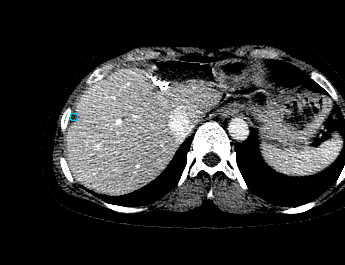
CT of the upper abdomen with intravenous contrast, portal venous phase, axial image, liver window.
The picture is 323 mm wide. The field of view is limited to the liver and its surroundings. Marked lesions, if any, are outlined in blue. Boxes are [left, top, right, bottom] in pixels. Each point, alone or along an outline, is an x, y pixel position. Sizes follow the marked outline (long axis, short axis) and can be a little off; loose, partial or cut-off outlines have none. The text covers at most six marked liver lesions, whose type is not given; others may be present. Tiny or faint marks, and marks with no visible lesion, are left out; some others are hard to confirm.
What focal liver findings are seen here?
This slice shows a hypoattenuating focal lesion in the right lobe, about 6 mm.